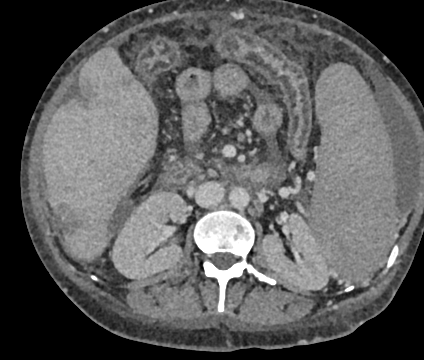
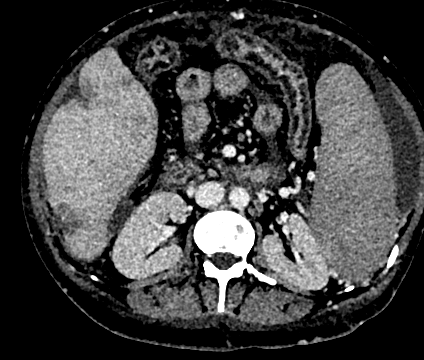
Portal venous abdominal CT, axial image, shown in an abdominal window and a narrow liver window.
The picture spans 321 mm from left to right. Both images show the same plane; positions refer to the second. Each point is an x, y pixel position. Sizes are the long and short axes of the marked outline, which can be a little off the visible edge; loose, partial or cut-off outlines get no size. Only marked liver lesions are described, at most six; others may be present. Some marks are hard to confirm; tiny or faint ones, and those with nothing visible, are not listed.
On this image: There are three marked areas on this slice; they are parts of two liver lesions. (1) 27 by 24 mm hypoattenuating lesion in the right lobe, at (66, 221). (2a) Poorly enhancing, hypoattenuating part, in the right lobe, anteriorly, at (86, 95). (2b) Poorly enhancing, hypoattenuating part, 10 by 8 mm, in the liver, at (126, 81). Lesion 1 is hypoattenuating to the liver parenchyma by about 40 HU (50 versus 90 HU). It enhances only in part, measuring from about 20 to 80 HU.
IMPRESSION: Multiple liver lesions. All are hypoattenuating to the liver.